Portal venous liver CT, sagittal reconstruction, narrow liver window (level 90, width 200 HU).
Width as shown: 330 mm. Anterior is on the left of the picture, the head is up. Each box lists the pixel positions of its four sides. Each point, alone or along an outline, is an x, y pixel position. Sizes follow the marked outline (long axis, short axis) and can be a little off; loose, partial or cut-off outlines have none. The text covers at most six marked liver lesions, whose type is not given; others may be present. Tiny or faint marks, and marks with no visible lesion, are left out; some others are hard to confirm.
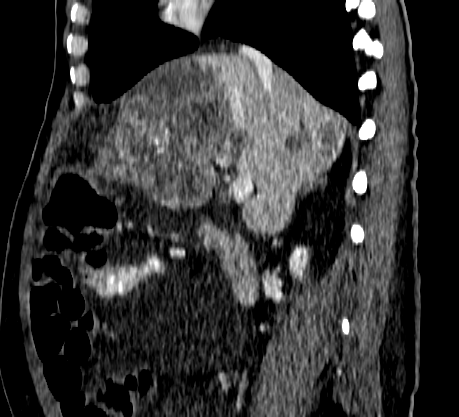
On this image: Three marked liver lesions are seen on this plane. (1) Large hypoattenuating lesion, in the liver, at (185, 94). (2) Hypoattenuating focal lesion, 25 x 14 mm, in the liver, outline (325, 122) (332, 122) (338, 131) (338, 135) (330, 155) (325, 155) (323, 152) (322, 142) (320, 138) (320, 128) (325, 124). (3) 14 x 12 mm poorly enhancing, hypoattenuating lesion in the liver, outline (292, 134) (295, 136) (300, 136) (302, 142) (300, 149) (298, 149) (297, 152) (291, 152) (286, 144) (288, 136) (291, 136). Lesion 1 measures about 60 HU against about 100 HU in the liver around it. It enhances only in part, measuring from about 35 to 90 HU. Its outline is notched, as when neighboring lesions touch.
Conclusion: Three liver lesions on this plane. All are hypoattenuating to the liver.